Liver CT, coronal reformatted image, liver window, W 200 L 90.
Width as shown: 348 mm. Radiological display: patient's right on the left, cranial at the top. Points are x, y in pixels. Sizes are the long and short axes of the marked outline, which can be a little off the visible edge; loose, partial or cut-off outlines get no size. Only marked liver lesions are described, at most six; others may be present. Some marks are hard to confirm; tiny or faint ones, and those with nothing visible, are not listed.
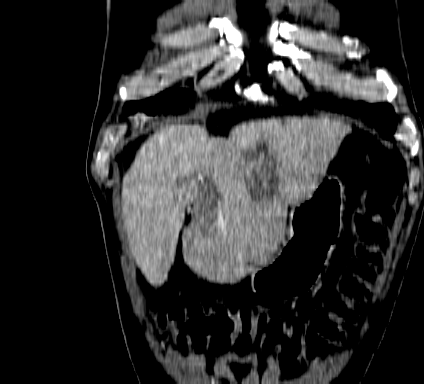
At least two marked liver lesions are seen on this plane. (1) Hypoattenuating mass, in the left hepatic lobe, at (259, 168). This plane passes near its edge. (2) Hypoattenuating mass, 48 x 23 mm, in the left lobe, at (206, 198). Lesion 1's attenuation is about 65 HU; the adjacent liver is about 105 HU.